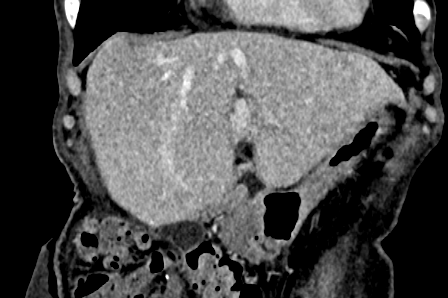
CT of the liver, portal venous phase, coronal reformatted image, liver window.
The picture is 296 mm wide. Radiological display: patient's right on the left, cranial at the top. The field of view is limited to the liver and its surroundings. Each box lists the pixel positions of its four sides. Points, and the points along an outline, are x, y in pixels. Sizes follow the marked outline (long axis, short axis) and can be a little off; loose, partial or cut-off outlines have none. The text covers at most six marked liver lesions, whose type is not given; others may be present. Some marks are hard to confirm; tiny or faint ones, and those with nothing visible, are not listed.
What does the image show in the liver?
There is a hypoattenuating focal lesion in the liver.
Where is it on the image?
Position: (202, 212).